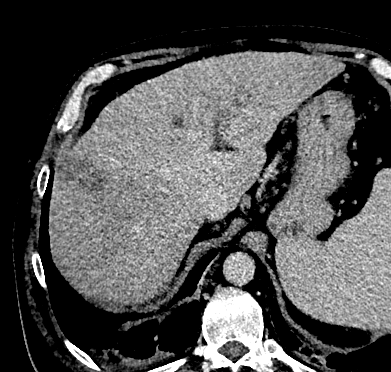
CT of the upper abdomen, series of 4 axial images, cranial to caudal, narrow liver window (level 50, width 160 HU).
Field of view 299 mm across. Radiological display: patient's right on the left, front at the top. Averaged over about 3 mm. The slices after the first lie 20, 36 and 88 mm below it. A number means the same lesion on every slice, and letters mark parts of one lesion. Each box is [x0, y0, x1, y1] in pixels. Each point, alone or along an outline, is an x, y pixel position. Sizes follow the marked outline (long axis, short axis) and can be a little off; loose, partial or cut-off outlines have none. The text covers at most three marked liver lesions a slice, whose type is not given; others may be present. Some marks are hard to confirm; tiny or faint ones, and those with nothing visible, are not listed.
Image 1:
This slice shows two marked liver lesions. (1) Faintly hypoattenuating mass, in the right hepatic lobe, at (75, 170). (2) Hypoattenuating lesion in the left lobe, at (178, 122). It is larger on the slices above. Lesion 1's attenuation is about 40 HU; the adjacent liver is about 55 HU.
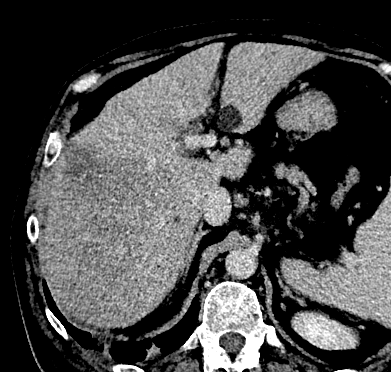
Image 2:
Three focal liver lesions are marked on this slice. (1) Large slightly hypoattenuating lesion mostly in the right hepatic lobe, at (108, 181). (3) Round hypoattenuating lesion, 2.0 x 1.8 cm, in the left liver lobe, within [218, 105, 241, 130]. (4) 0.4 cm hypoattenuating lesion in the liver, within [174, 217, 179, 221]. Lesion 4 is too small to characterize. Lesion 1 measures about 45 HU against about 60 HU in the liver around it.
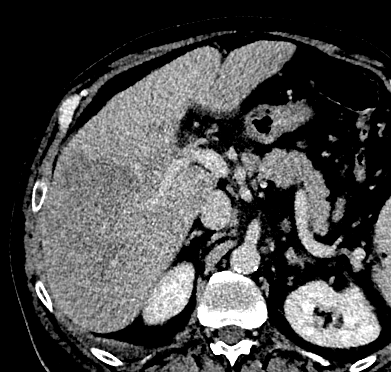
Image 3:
This slice shows two marked liver lesions. (1) Faintly hypoattenuating lesion, 5.7 x 3.1 cm, mostly in the right hepatic lobe, within [63, 152, 136, 203]. (5) Hypoattenuating lesion, in the liver, at (159, 128). This slice passes near its lower end. Lesion 1 measures about 45 HU against about 60 HU in the liver around it.
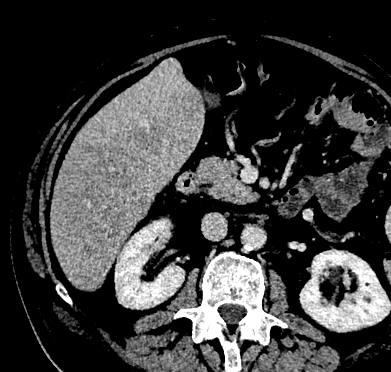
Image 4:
(6) A faintly hypoattenuating focal lesion is seen in the liver. It measures about 50 HU against about 65 HU in the liver around it. Position: (146, 138).
Conclusion: Six marked liver lesions are seen on these slices in both lobes.